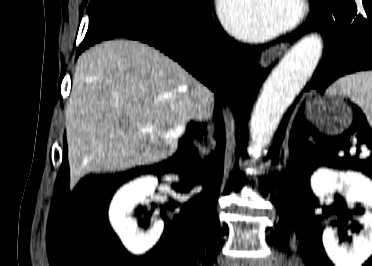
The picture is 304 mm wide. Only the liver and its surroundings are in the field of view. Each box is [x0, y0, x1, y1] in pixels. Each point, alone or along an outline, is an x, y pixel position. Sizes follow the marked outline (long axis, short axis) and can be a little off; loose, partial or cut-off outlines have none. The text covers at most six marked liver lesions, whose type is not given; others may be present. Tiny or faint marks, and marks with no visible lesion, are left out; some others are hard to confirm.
CT of the liver, portal venous phase, coronal reformatted image, narrow liver window (level 90, width 180 HU).
On this image: This plane shows a hypoattenuating lesion in the right lobe. Its attenuation is about 90 HU; the adjacent liver is about 115 HU. Location on the image: (163, 146).
Conclusion: Hypoattenuating lesion in the right lobe.